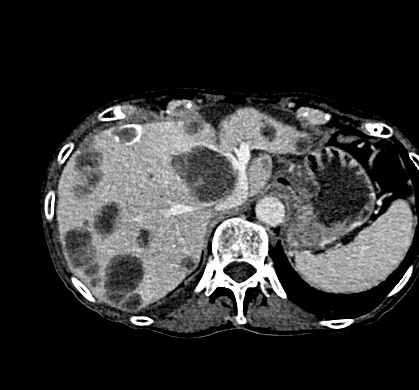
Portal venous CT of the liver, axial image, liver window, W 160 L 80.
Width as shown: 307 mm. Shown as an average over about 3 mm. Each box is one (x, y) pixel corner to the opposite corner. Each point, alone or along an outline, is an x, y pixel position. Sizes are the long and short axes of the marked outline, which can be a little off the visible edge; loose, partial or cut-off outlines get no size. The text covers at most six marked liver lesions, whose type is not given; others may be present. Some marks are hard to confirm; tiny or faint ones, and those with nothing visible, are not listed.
FINDINGS: This slice shows ten marked areas, which belong to six liver lesions. (1a) Hypoattenuating part, 7.6 x 3.7 cm overall, in the right hepatic lobe, outline 76,228 91,232 96,259 102,268 113,257 119,255 129,254 140,259 142,277 136,292 140,296 141,303 136,309 129,310 111,303 106,299 100,281 92,283 71,267 64,248 64,236 68,231. (2) Hypoattenuating, poorly enhancing mass, 5.1 x 3.8 cm, in the liver, within (172, 146) to (237, 202). (1b) Hypoattenuating part, 3.7 x 2.0 cm, in the right hepatic lobe, within (74, 147) to (101, 196). (1c) Hypoattenuating, poorly enhancing part, 2.6 x 1.8 cm, in the right liver lobe, within (93, 203) to (120, 235). (3) Ovoid hypoattenuating focal lesion, in the right lobe, anteriorly, at (124, 134). This slice passes near its upper end. (1d) Poorly enhancing, hypoattenuating part, 1.4 x 1.1 cm, in the right liver lobe, within (137, 229) to (152, 246). Part 1a's attenuation is about 45 HU; the adjacent liver is about 100 HU. It enhances only in part, measuring from about 25 to 80 HU. It could be a cluster of lesions or two adjacent lesions that have merged. Its margin is well defined.
Conclusion: Multiple liver lesions in both lobes, up to 7.6 cm here. All are hypoattenuating to the liver.